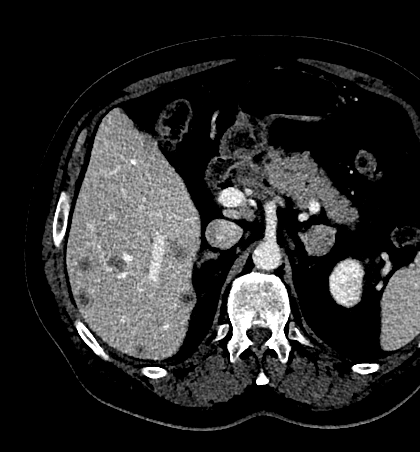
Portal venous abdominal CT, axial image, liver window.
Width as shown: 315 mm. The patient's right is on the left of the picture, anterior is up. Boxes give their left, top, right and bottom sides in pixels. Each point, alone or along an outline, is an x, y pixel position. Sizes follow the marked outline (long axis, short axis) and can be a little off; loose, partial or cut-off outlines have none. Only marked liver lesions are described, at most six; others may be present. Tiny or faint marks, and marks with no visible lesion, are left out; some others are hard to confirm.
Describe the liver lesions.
This slice shows six marked liver lesions. (1) Hypoattenuating lesion, 1.3 x 1.1 cm, in the right lobe, within left=108, top=256, right=124, bottom=271. (2) 1.5 x 0.9 cm oval hypoattenuating lesion in the right lobe, within left=171, top=242, right=186, bottom=258. (3) 1.0 x 1.0 cm round hypoattenuating focal lesion in the right liver lobe, within left=78, top=258, right=91, bottom=270. (4) Rounded poorly enhancing, hypoattenuating lesion, 1.1 x 1.0 cm, in the right liver lobe, posteriorly, within left=78, top=292, right=90, bottom=305. (5) Hypoattenuating, poorly enhancing focal lesion, 1.0 x 0.8 cm, in the right hepatic lobe, posteriorly, within left=180, top=293, right=193, bottom=304. (6) Hypoattenuating lesion, 0.6 cm, in the right hepatic lobe, posteriorly, within left=136, top=346, right=143, bottom=352.
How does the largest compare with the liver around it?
Lesion 1's attenuation is about 70 HU; the adjacent liver is about 115 HU.